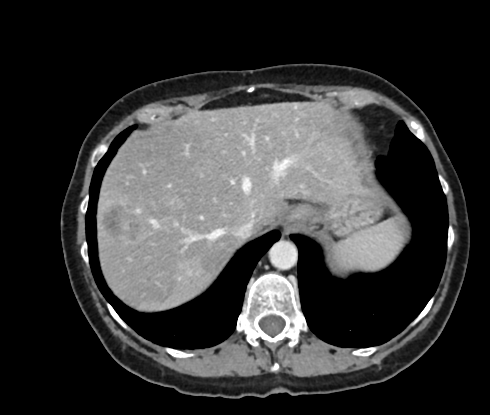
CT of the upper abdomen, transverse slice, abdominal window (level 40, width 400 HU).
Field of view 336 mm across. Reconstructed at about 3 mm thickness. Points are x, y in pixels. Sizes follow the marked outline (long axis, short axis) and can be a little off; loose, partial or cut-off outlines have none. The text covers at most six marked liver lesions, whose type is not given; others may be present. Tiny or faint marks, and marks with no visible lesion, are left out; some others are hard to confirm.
FINDINGS: A hypoattenuating focal lesion is seen in the right hepatic lobe; it measures about 2.8 x 2.1 cm on this slice. It measures about 65 HU against about 95 HU in the liver around it. It is heterogeneous, ranging from about 40 to 105 HU.
Conclusion: Hypoattenuating focal lesion in the right hepatic lobe, 2.8 cm on this slice.